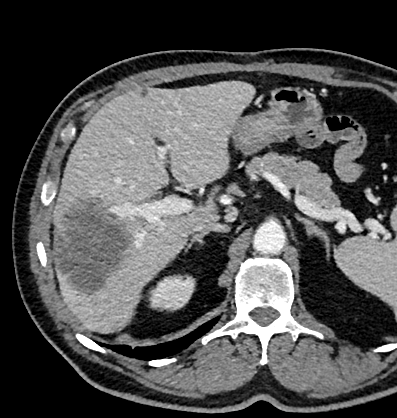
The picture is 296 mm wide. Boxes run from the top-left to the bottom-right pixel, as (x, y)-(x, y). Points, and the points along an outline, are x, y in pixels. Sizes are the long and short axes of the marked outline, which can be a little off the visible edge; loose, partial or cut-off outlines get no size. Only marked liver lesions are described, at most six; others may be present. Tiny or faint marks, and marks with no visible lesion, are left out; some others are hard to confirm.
CT of the liver, transverse slice, soft-tissue window, W 350 L 50.
On this image: Two focal liver lesions are marked on this slice. (1) 73 by 62 mm round hypoattenuating mass in the right hepatic lobe, within (51, 197)-(133, 294). (2) 6 mm hypoattenuating lesion in the liver, within (141, 89)-(147, 95). Lesion 2 is too small to characterize. Lesion 1 is hypoattenuating to the liver parenchyma by about 65 HU (35 versus 100 HU).
Summary: Multiple liver lesions, up to 7.3 cm here.